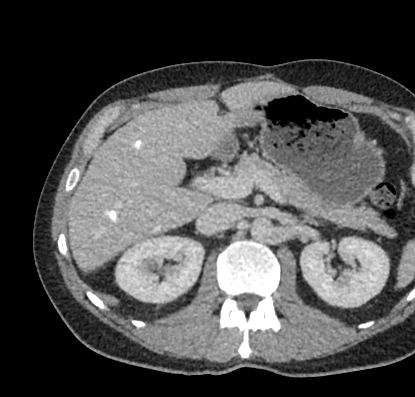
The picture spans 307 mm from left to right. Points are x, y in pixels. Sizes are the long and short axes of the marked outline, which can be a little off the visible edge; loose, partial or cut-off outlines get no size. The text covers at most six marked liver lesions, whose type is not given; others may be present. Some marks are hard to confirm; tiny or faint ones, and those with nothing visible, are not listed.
Portal venous liver CT, axial image, abdominal window (level 40, width 400 HU).
Two marked liver lesions are seen on this slice. (1) 0.6 cm markedly hyperattenuating lesion in the right hepatic lobe, toward the front, at (138, 144). (2) Markedly hyperattenuating focal lesion in the right liver lobe, at (112, 215). Lesion 1 is too small to characterize.